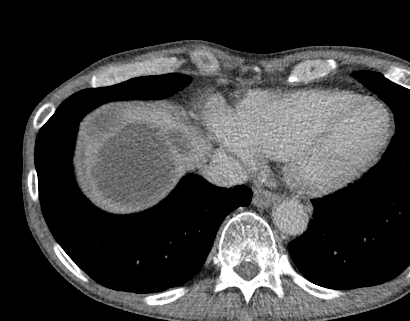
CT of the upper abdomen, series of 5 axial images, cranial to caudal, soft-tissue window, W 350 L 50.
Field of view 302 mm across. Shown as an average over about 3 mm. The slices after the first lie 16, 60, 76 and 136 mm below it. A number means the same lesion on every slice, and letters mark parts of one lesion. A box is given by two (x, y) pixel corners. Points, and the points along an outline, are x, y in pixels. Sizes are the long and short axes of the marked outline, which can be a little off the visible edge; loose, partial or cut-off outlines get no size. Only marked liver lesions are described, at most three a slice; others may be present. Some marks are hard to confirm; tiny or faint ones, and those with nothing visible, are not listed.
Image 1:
(1) There is a hypoattenuating mass mainly in the right lobe, abutting the liver capsule, measuring about 8.2 x 6.5 cm overall. It measures about 25 HU against about 70 HU in the liver around it. Its outline is notched, as when neighboring lesions touch. Location on the image: (83, 107)-(192, 207).
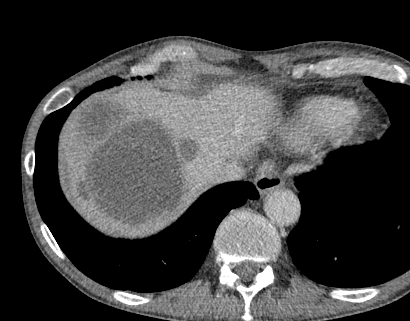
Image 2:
(1) This slice shows a hypoattenuating mass lesion mainly in the right lobe, about 10.4 x 8.3 cm. It is hypoattenuating to the liver parenchyma by about 55 HU (30 versus 85 HU). Location on the image: (76, 99)-(197, 225).
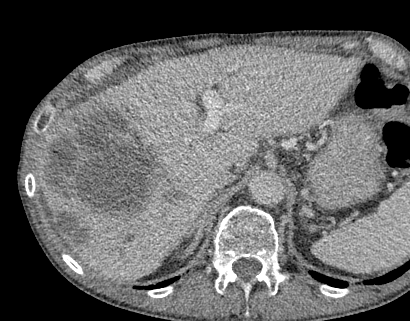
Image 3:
This slice shows three marked areas that join into one lesion outside it. (1a) Hypoattenuating part, 8.9 x 8.2 cm, in the right lobe, within (44, 100)-(162, 215). (1b) 2.9 x 1.8 cm oval hypoattenuating part in the right lobe, toward the back, within (52, 212)-(88, 244). (1c) Oval hypoattenuating part, 1.3 x 1.0 cm, in the right liver lobe, within (165, 189)-(182, 202). Part 1a is hypoattenuating to the liver parenchyma by about 50 HU (35 versus 85 HU).
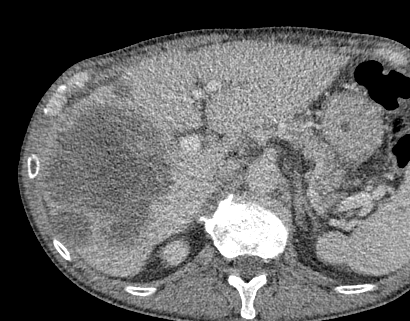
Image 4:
This slice shows three marked areas, which belong to two liver lesions. (1a) Hypoattenuating part, 10.8 x 9.5 cm, in the right hepatic lobe, within (39, 103)-(171, 246). (1b) Hypoattenuating part, 3.4 x 2.6 cm, in the right hepatic lobe, toward the back, within (50, 208)-(92, 246). (2) 1.5 x 1.3 cm round hypoattenuating lesion in the right hepatic lobe, anteriorly, within (113, 80)-(130, 98). Part 1a is hypoattenuating to the liver parenchyma by about 50 HU (35 versus 85 HU).
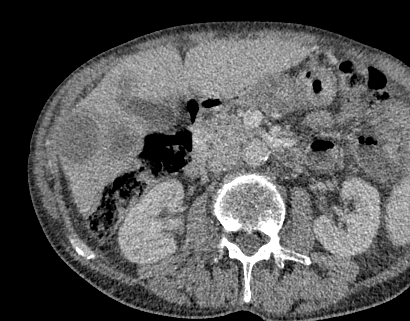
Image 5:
Two focal liver lesions are marked on this slice. (1) Large hypoattenuating mass in the right liver lobe, at (77, 137). This slice passes near its lower end. (3) Ovoid hypoattenuating lesion, 1.6 x 1.1 cm, in the right hepatic lobe, anteriorly, within (118, 75)-(133, 96). Lesion 1 is hypoattenuating to the liver parenchyma by about 35 HU (40 versus 75 HU).
IMPRESSION: The scan holds three marked liver lesions in the right lobe.